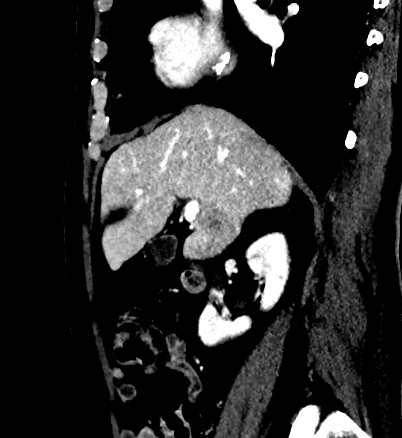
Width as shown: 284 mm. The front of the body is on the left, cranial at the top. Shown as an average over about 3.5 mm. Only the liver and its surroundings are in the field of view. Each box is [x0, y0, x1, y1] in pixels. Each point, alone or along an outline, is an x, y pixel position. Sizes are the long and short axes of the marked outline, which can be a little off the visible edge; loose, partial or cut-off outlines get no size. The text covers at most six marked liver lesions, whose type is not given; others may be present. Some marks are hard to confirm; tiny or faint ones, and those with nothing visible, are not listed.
CT abdomen, sagittal reformatted image, liver window.
On this image: There is a faintly hypoattenuating lesion in the right lobe. Its attenuation is about 100 HU; the adjacent liver is about 115 HU. It lies at (213, 222).
Conclusion: Faintly hypoattenuating lesion in the right lobe on this plane.